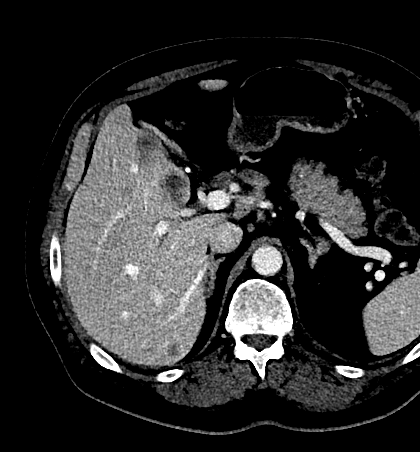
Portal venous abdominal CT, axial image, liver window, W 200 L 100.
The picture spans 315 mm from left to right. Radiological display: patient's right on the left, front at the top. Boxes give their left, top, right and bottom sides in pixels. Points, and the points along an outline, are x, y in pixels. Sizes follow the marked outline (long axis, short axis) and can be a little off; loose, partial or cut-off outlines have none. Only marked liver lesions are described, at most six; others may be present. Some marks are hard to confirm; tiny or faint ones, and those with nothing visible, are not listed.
Findings: This slice shows three marked areas, which belong to two liver lesions. (1a) Round hypoattenuating part in the liver, at (174, 185). It is larger on the slices above. (1b) Hypoattenuating part in the liver, at (147, 145). This slice passes near its lower end. (2) Hypoattenuating lesion, 10 by 9 mm, in the right hepatic lobe, posteriorly, outline (174, 344) (177, 345) (179, 349) (179, 354) (176, 356) (172, 356) (168, 352) (169, 347). Part 1a's attenuation is about 65 HU; the adjacent liver is about 120 HU. It enhances only in part, measuring from about 30 to 100 HU.
Conclusion: Multiple liver lesions. All are hypoattenuating to the liver.